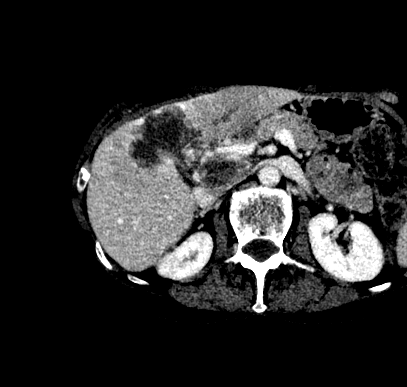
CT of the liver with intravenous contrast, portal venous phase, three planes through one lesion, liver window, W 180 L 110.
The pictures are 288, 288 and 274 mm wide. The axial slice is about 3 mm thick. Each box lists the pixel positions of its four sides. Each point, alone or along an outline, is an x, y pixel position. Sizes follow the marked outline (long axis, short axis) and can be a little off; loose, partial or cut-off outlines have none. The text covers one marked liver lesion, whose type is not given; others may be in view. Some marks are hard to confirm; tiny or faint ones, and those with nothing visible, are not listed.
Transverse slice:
This slice shows a hypoattenuating lesion mainly in the right lobe, about 5.2 x 3.6 cm. It measures about 50 HU against about 125 HU in the liver around it. It is partially enhancing, ranging from about 30 to 90 HU. Position: left=130, top=107, right=200, bottom=168.
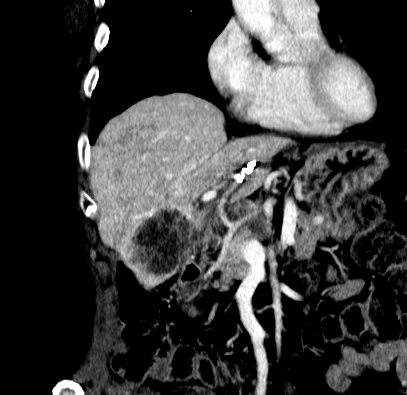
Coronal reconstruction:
5.2 x 4.4 cm. Position: left=130, top=209, right=198, bottom=275.
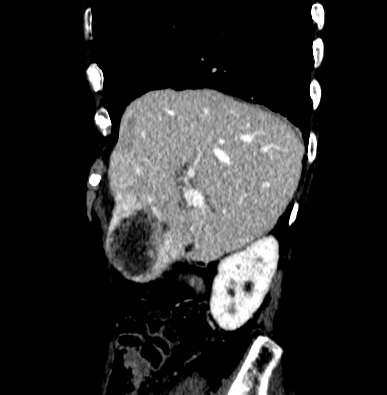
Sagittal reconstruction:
4.8 x 3.6 cm. Location on the image: left=108, top=209, right=167, bottom=275.
Impression: The lesion has a longest axial diameter of 52 mm over all slices, spans 52 mm from top to bottom and holds about 42 mL.